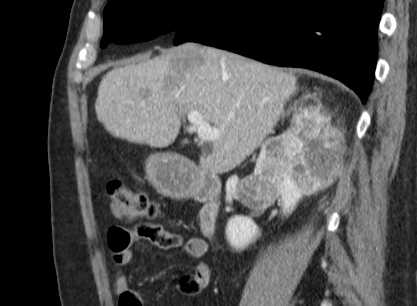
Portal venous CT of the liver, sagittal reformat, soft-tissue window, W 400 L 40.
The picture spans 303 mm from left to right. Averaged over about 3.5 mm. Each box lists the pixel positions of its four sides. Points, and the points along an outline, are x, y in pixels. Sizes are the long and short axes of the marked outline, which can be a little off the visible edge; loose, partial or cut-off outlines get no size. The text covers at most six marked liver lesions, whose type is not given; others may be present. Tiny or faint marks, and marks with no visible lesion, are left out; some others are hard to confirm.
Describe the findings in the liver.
Two focal liver lesions are marked on this plane. (1) 39 by 20 mm hypoattenuating mass lesion in the liver, outline (188, 47) (196, 48) (202, 55) (203, 62) (202, 64) (197, 66) (194, 71) (186, 74) (183, 82) (178, 89) (173, 90) (170, 93) (166, 93) (162, 89) (162, 81) (168, 69) (169, 59) (174, 52). (2) Hypoattenuating focal lesion, 9 mm, in the liver, outline (141, 88) (148, 88) (150, 91) (148, 97) (141, 97) (139, 94). Lesion 2 is too small to characterize.
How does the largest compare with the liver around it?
Lesion 1 is hypoattenuating to the liver parenchyma by about 35 HU (70 versus 105 HU).